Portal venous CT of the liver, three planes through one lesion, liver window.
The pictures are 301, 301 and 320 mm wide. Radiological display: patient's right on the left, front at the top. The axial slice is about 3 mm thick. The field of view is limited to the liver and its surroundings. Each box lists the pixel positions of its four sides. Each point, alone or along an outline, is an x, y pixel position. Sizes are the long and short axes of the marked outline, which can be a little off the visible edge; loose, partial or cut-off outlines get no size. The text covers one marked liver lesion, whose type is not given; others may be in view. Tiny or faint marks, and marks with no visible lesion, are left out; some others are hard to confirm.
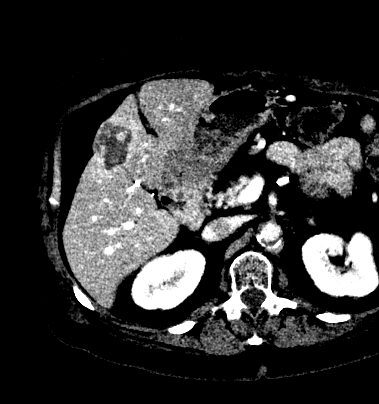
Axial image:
A hypoattenuating mass is seen in the right hepatic lobe, anteriorly, subcapsular; it measures about 37 x 28 mm on this slice. It measures about 55 HU against about 110 HU in the liver around it. It enhances only in part, measuring from about 30 to 110 HU. It is well circumscribed. It lies within left=95, top=122, right=131, bottom=168.
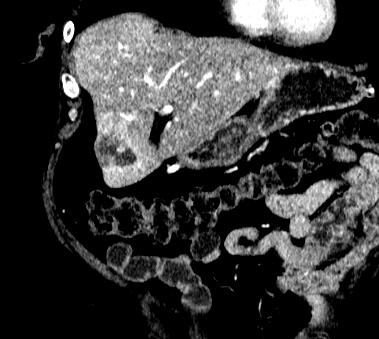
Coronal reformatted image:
34 x 27 mm. Its bounding box is left=96, top=134, right=135, bottom=165.
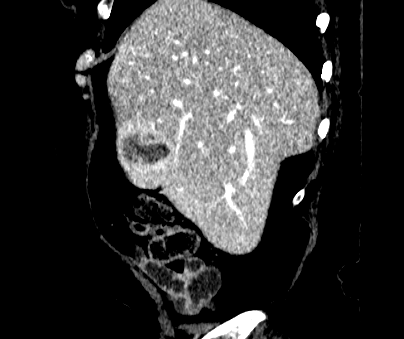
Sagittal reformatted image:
37 x 25 mm. Its bounding box is left=122, top=134, right=168, bottom=164.
IMPRESSION: The lesion is 3.3 x 3.7 x 2.7 cm in extent (transverse x anteroposterior x craniocaudal), about 14 mL.